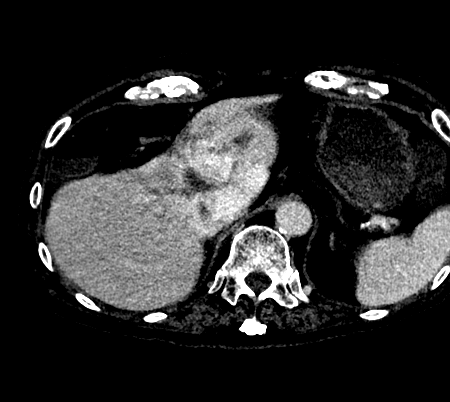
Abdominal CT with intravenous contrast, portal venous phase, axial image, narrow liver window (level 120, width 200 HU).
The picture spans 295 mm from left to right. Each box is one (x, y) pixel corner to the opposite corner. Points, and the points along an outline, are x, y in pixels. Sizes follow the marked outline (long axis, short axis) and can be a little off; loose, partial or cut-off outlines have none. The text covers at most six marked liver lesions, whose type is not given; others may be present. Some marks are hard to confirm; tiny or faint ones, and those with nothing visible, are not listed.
A large heterogeneously enhancing lesion is seen in the liver. Its values run from about 75 to 200 HU. It lies at (216, 181).